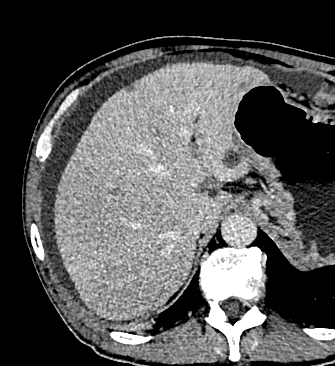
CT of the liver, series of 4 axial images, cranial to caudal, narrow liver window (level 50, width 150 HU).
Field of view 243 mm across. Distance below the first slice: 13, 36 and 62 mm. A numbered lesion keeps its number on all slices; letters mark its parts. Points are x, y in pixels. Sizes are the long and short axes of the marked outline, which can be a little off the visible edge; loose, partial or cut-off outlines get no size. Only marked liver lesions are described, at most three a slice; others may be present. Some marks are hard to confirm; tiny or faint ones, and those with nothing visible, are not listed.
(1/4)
This slice shows four marked liver lesions. (1) 1.7 x 1.4 cm hypoattenuating lesion in the liver, at (209, 186). (2) 1.5 x 1.4 cm hypoattenuating lesion in the left liver lobe, at (231, 158). (3) 0.7 x 0.5 cm hypoattenuating lesion in the liver, at (130, 87). At this size, lesion 3 is too small to characterize. Lesion 1 measures about 40 HU against about 75 HU in the liver around it.
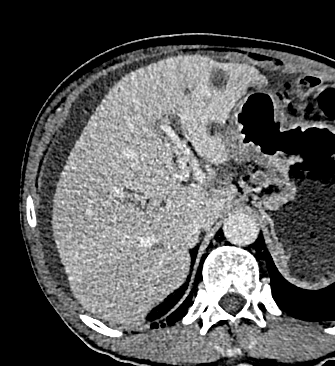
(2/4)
This slice shows two marked liver lesions. (4) Round hypoattenuating lesion, 1.6 x 1.5 cm, in the left lobe, at (218, 79). (5) Round hypoattenuating lesion, 1.3 x 1.1 cm, in the left lobe, at (213, 128). Lesion 4's attenuation is about 30 HU; the adjacent liver is about 80 HU.
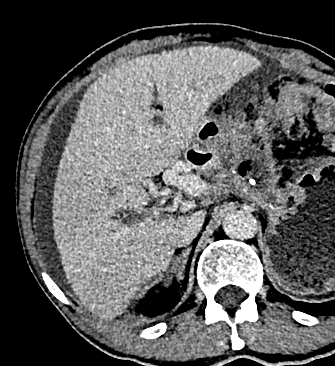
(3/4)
This slice shows three marked liver lesions. (6) Hypoattenuating lesion, in the right liver lobe, at (128, 216). (7) 1.0 x 0.8 cm hypoattenuating lesion in the liver, at (157, 120). (8) Hypoattenuating lesion, 0.7 cm, in the right lobe, at (112, 191). At this size, lesion 8 is too small to characterize. Lesion 6 is hypoattenuating to the liver parenchyma by about 40 HU (30 versus 70 HU).
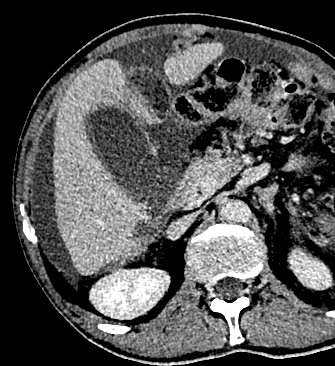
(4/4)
(9) This slice shows a hypoattenuating lesion in the right lobe, about 1.8 x 1.7 cm. Its attenuation is about 30 HU; the adjacent liver is about 70 HU. Location on the image: (145, 232).
IMPRESSION: More than 15 liver lesions are marked in the scan in both lobes. The largest by volume spans 23 mm transverse, 18 mm anteroposterior and 21 mm craniocaudal, volume about 2.8 mL.